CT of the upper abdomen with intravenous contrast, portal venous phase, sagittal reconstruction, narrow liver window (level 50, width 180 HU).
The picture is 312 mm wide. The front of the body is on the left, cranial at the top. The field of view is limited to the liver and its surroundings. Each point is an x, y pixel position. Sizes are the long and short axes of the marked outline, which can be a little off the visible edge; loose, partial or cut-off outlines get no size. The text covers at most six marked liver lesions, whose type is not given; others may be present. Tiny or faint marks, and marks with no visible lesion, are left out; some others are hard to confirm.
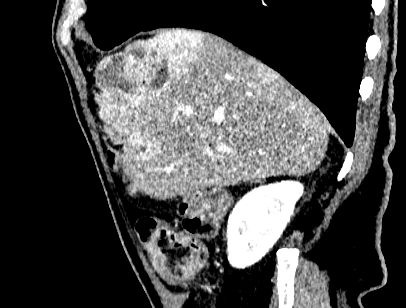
This plane shows at least three marked liver lesions. (1) Hypoattenuating mass lesion, 5.6 x 3.5 cm, in the liver, at (139, 68). (2) Hyperattenuating lesion, mostly in the right hepatic lobe, at (146, 150). (3) Hyperattenuating focal lesion, in the right lobe, at (270, 75). Lesion 1 is hypoattenuating to the liver parenchyma by about 20 HU (70 versus 90 HU). It enhances only in part, measuring from about 30 to 110 HU.